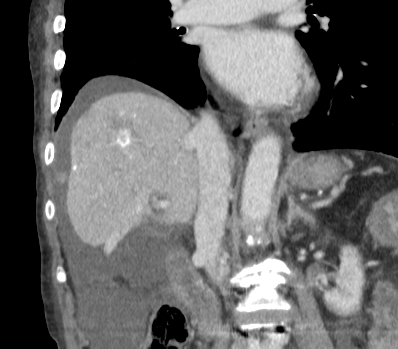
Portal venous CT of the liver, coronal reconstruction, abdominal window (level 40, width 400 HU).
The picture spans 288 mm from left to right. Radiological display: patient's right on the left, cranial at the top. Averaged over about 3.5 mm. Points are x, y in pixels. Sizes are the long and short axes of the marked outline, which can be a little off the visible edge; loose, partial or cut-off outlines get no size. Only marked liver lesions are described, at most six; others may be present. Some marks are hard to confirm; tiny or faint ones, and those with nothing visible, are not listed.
FINDINGS: A heterogeneous lesion is seen in the right hepatic lobe. It is heterogeneous, ranging from about 65 to 200 HU. Position: (120, 132).
Conclusion: Heterogeneous lesion in the right hepatic lobe.